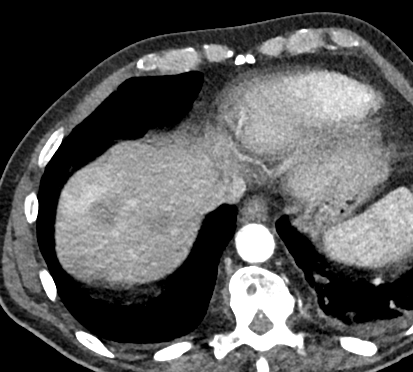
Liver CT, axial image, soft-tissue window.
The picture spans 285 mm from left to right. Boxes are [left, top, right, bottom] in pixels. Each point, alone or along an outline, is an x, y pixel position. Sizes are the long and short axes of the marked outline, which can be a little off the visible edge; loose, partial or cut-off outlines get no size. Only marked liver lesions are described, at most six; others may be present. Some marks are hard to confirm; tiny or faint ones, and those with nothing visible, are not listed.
This slice shows two marked liver lesions. (1) 2.3 x 2.0 cm hypoattenuating lesion in the right hepatic lobe, outline 109,197 118,198 121,202 121,206 118,210 118,215 114,224 111,226 105,226 97,223 92,217 90,209 94,203. (2) 1.5 x 1.3 cm round hypoattenuating lesion in the right hepatic lobe, outline 159,213 168,215 170,219 169,226 164,232 161,233 152,229 150,223 151,219. Lesion 1 measures about 65 HU against about 115 HU in the liver around it.